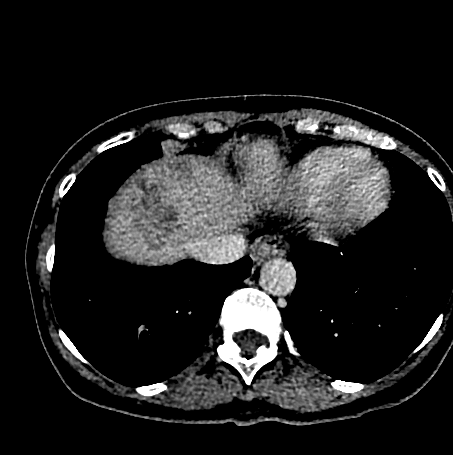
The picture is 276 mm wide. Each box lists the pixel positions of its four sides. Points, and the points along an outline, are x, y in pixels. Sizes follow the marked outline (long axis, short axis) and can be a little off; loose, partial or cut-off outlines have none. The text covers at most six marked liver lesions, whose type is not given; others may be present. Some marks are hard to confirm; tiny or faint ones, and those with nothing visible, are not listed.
Portal venous CT of the liver, axial image, liver window.
Description: A hypoattenuating lesion is seen mainly in the right lobe. It is larger on the slices below. It is hypoattenuating to the liver parenchyma by about 20 HU (65 versus 85 HU). It lies at (160, 222).
Conclusion: Hypoattenuating lesion mainly in the right lobe.